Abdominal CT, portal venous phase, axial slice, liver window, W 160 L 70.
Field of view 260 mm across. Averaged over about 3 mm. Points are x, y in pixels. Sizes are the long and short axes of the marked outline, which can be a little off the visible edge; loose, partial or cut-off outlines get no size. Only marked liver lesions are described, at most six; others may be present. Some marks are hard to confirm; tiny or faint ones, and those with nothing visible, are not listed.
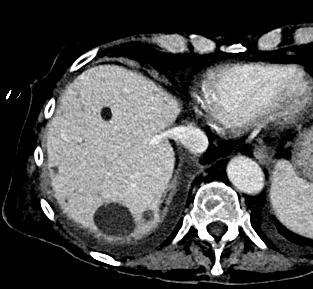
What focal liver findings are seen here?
This slice shows four marked areas, which belong to three liver lesions. (1a) 3.6 x 2.9 cm hypoattenuating part in the right hepatic lobe, posteriorly, at (113, 220). (2) 1.2 x 0.9 cm hypoattenuating focal lesion in the right liver lobe, at (106, 115). (1b) Rounded hypoattenuating part, 1.0 x 0.9 cm, in the right hepatic lobe, toward the back, at (148, 215). (3) 0.5 cm hypoattenuating lesion in the right lobe, at (55, 169). Lesion 3 is too small to characterize.
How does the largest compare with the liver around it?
Part 1a is hypoattenuating to the liver parenchyma by about 75 HU (20 versus 95 HU). It is well circumscribed.